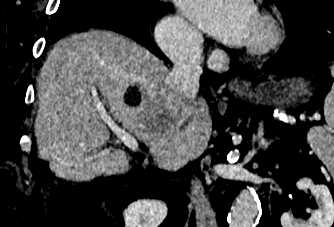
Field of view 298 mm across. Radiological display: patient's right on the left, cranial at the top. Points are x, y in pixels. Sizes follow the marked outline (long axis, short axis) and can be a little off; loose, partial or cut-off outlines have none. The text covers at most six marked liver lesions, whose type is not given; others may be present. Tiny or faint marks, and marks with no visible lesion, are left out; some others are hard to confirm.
CT of the upper abdomen with intravenous contrast, portal venous phase, coronal reformat, narrow liver window (level 100, width 180 HU).
FINDINGS: Two focal liver lesions are marked on this plane. (1) Hypoattenuating lesion, mainly in the right lobe, at (157, 122). Only its margin lies in this plane. (2) 19 x 15 mm hypoattenuating focal lesion in the right hepatic lobe, at (132, 96). Lesion 1's attenuation is about 75 HU; the adjacent liver is about 100 HU.
IMPRESSION: Multiple liver lesions in the right lobe.